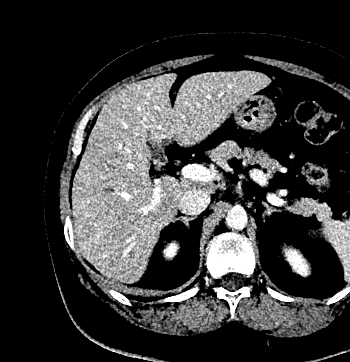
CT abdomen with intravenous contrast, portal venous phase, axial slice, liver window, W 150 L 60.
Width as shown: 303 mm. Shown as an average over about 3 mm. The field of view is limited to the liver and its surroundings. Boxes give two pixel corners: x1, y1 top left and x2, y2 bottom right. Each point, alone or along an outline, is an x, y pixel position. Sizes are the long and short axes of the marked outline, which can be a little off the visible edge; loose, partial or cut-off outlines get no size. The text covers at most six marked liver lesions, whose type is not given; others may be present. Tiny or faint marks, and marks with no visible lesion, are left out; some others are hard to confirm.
On this image: A hypoattenuating focal lesion is seen in the right lobe; it measures about 0.7 x 0.5 cm on this slice. At this size it is too small to characterize. It lies within x1=105 y1=187 x2=112 y2=191.
Summary: Hypoattenuating focal lesion in the right lobe, 7 mm on this slice.